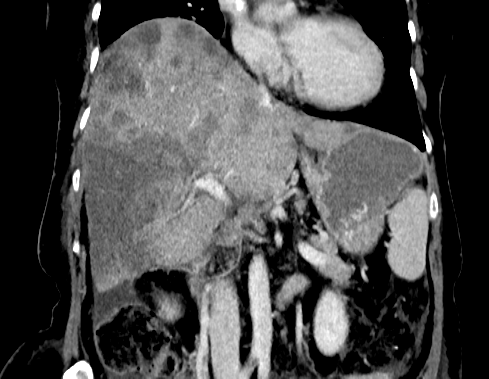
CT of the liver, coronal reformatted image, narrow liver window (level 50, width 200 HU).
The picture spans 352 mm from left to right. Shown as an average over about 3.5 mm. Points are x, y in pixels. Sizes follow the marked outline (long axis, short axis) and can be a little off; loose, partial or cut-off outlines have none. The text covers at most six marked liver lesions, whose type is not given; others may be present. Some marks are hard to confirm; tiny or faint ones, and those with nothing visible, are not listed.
{"findings": "One marked liver lesion appears as at least two separate parts on this plane. (1a) Large hypoattenuating part mainly in the right lobe, at (123, 203). (1b) Large lobulated hypoattenuating part, in the right hepatic lobe, abutting the liver capsule, at (117, 74).", "appearance": "Part 1a's attenuation is about 35 HU; the adjacent liver is about 65 HU. It may consist of adjoining lesions."}